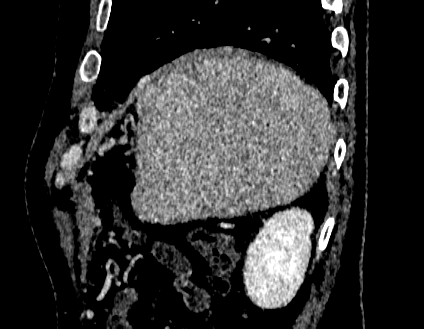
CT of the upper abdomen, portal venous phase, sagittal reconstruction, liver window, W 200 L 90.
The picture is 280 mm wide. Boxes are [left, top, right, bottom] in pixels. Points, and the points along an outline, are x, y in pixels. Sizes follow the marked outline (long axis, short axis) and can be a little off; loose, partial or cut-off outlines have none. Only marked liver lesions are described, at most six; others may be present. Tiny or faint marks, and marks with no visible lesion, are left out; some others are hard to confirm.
Findings: No liver lesion is outlined on this plane. Liver attenuation is about 100 HU.